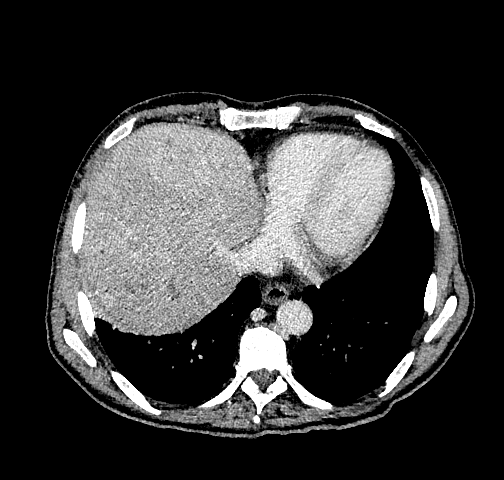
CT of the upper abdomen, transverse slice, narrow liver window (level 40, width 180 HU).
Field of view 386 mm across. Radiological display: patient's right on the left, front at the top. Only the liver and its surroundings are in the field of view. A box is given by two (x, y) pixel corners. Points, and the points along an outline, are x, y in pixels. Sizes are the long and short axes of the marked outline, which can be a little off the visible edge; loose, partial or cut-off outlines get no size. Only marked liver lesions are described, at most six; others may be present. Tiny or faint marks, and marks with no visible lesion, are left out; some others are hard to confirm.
Description: This slice shows at least two marked liver lesions. (1) Hypoattenuating lesion, 1.3 x 0.9 cm, in the right lobe, outline (170, 283) (177, 285) (181, 289) (181, 293) (178, 297) (172, 297) (168, 287). (2) 0.4 cm hypoattenuating focal lesion in the liver, within (167, 140)-(170, 144). Lesion 2 is too small to characterize. Lesion 1's attenuation is about 40 HU; the adjacent liver is about 65 HU.
Summary: Multiple liver lesions, up to 1.3 cm here.